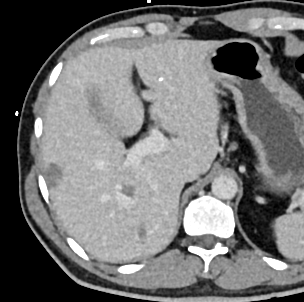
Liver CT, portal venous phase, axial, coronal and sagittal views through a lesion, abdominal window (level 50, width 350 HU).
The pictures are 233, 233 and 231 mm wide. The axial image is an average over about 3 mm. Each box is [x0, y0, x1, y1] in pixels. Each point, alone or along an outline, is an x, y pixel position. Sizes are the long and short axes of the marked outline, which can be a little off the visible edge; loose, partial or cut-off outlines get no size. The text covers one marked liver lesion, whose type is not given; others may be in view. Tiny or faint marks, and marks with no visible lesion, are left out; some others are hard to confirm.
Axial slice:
This slice shows a hypoattenuating, poorly enhancing lesion in the right lobe, about 19 by 15 mm. Its attenuation is about 55 HU; the adjacent liver is about 115 HU. It is well circumscribed. Its bounding box is [44, 163, 62, 187].
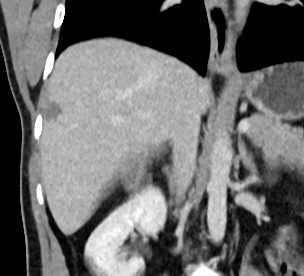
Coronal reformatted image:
15 by 14 mm. Its bounding box is [44, 102, 62, 120].
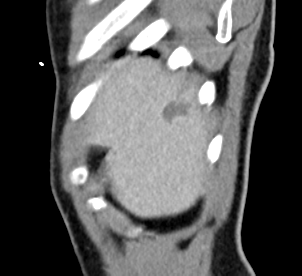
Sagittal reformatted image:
20 by 14 mm. Location on the image: [163, 102, 187, 122].
IMPRESSION: The lesion is 1.5 x 1.9 x 1.6 cm in extent (transverse x anteroposterior x craniocaudal), about 2 mL.